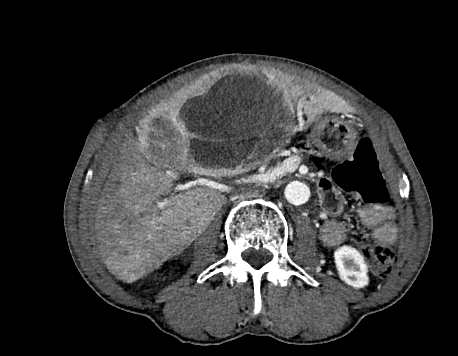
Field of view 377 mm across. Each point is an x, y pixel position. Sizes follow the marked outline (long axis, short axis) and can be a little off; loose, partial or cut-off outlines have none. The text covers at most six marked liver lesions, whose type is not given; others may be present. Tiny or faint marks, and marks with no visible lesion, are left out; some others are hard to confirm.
Liver CT, portal venous phase, axial image, liver window.
Findings: One marked liver lesion appears as two separate parts on this slice. (1a) Round poorly enhancing, hypoattenuating part, 94 by 79 mm, mostly in the left hepatic lobe, at (245, 119). (1b) Mildly hypoattenuating part mainly in the right lobe, at (164, 143). Part 1a is hypoattenuating to the liver parenchyma by about 55 HU (35 versus 90 HU).